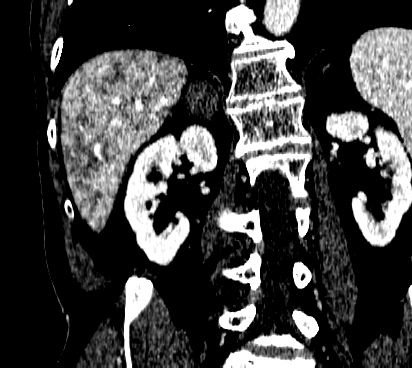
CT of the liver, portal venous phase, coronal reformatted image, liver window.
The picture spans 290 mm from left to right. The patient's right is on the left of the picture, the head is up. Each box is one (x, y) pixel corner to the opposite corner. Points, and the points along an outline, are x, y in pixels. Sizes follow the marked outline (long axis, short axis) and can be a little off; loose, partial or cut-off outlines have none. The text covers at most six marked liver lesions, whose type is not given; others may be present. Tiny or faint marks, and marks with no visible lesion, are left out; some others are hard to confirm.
Findings: There is a large hypoattenuating mass lesion in the right hepatic lobe. It measures about 90 HU against about 110 HU in the liver around it. It shows heterogeneous contrast enhancement, from about 60 to 140 HU. It could be a cluster of lesions or two adjacent lesions that have merged. Location on the image: (84, 157).
Impression: Large hypoattenuating mass lesion in the right hepatic lobe on this plane.